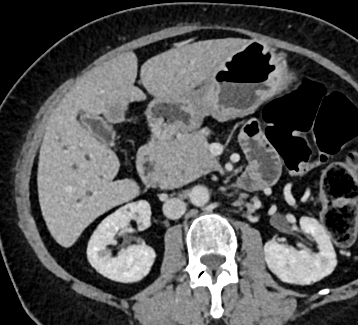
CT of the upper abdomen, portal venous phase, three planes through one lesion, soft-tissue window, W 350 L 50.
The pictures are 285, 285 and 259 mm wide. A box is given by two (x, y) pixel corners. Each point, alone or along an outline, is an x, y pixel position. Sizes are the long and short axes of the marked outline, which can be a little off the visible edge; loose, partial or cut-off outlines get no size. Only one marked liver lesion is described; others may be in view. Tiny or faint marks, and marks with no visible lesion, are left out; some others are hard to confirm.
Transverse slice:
There is a round poorly enhancing, hypoattenuating focal lesion in the liver, subcapsular, measuring about 16 by 14 mm. Its attenuation is about 50 HU; the adjacent liver is about 85 HU. Outline: (113, 103) (119, 103) (121, 105) (122, 116) (121, 119) (117, 121) (112, 121) (107, 114) (107, 107).
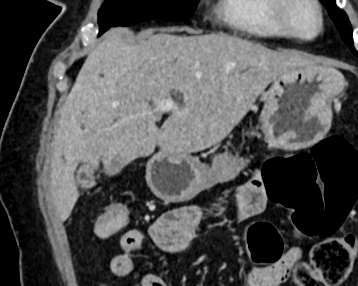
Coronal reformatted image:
16 by 12 mm. Its edge follows (115, 154) (119, 154) (123, 159) (123, 163) (119, 170) (115, 172) (110, 172) (108, 170) (108, 163).
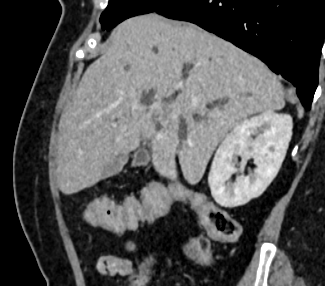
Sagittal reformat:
23 by 11 mm. Outline: (117, 153) (123, 153) (125, 156) (122, 165) (117, 171) (107, 173) (106, 175) (104, 175) (102, 172) (102, 167) (104, 164) (109, 162).
IMPRESSION: The lesion has a longest axial diameter of 16 mm over all slices, spans 18 mm from top to bottom and holds about 1.9 mL.